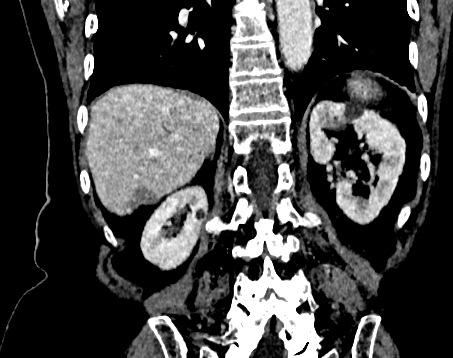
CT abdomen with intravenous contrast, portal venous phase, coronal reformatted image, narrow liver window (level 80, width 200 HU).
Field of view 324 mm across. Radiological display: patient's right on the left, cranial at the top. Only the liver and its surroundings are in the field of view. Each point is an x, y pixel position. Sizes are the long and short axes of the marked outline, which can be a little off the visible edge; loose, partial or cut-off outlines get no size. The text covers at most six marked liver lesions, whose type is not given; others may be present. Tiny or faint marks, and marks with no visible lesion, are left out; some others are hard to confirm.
FINDINGS: A hypoattenuating lesion is seen in the right hepatic lobe, abutting the liver capsule; it measures about 2.1 x 1.4 cm on this plane. It is hypoattenuating to the liver parenchyma by about 40 HU (65 versus 105 HU).
Conclusion: Hypoattenuating lesion in the right hepatic lobe, up to 2.1 cm here.